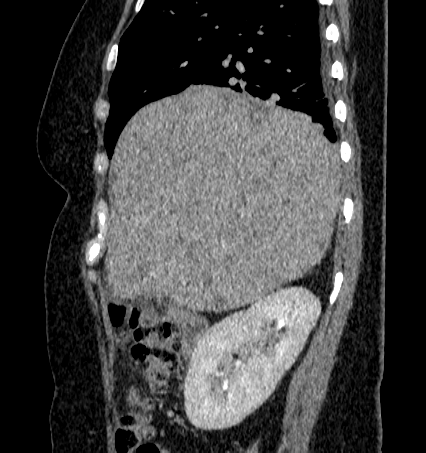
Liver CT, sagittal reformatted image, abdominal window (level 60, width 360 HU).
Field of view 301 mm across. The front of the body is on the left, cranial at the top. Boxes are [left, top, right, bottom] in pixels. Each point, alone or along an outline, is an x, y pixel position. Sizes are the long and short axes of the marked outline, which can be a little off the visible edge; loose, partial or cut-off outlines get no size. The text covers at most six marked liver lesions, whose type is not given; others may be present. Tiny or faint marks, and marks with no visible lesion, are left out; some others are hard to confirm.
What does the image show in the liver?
There is a hypoattenuating focal lesion in the right lobe, measuring about 9 mm.
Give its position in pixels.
Position: [214, 296, 225, 307].